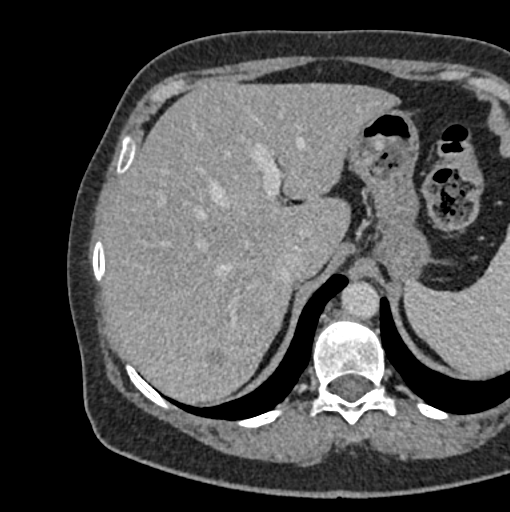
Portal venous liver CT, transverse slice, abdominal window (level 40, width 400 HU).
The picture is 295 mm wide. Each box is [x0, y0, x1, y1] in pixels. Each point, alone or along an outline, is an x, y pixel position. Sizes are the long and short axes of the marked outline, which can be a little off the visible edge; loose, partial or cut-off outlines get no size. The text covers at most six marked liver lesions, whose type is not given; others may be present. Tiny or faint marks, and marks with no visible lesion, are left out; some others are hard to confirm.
On this image: Hypoattenuating, poorly enhancing lesion in the right lobe, about 12 by 10 mm. It is hypoattenuating to the liver parenchyma by about 40 HU (45 versus 85 HU). Outline: 215,349 218,349 225,355 225,361 220,366 213,366 207,361 207,353.
Impression: Hypoattenuating, poorly enhancing lesion in the right lobe, up to 1.2 cm here.